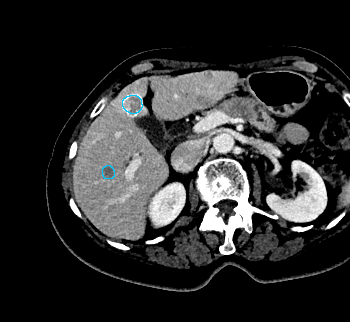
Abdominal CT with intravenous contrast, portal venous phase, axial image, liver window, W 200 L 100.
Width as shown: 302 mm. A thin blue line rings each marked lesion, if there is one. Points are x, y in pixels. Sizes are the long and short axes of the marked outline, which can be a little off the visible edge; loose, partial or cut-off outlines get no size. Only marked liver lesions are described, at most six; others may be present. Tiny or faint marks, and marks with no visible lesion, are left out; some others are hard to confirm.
Description: Two focal liver lesions are marked on this slice. (1) Rounded slightly hypoattenuating lesion, 1.7 x 1.5 cm, in the right liver lobe, toward the front, at (132, 104). (2) Hypoattenuating focal lesion, 1.1 x 1.0 cm, in the right hepatic lobe, at (108, 172). Lesion 1 measures about 110 HU against about 125 HU in the liver around it.
IMPRESSION: Multiple liver lesions in the right lobe, up to 1.7 cm here.